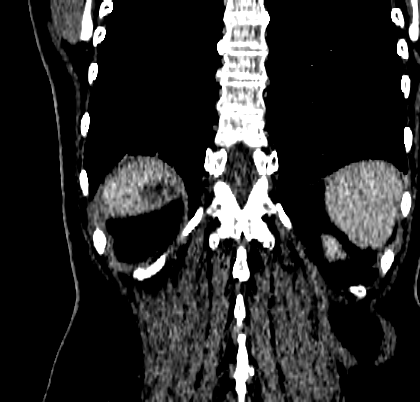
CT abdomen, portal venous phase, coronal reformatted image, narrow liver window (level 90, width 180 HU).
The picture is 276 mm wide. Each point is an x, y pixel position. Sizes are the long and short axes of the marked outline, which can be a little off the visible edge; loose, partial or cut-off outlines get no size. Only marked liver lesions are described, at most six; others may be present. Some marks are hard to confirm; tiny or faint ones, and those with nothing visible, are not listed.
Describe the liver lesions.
Poorly enhancing, hypoattenuating lesion in the right hepatic lobe, about 20 by 12 mm.
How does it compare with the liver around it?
It measures about 45 HU against about 100 HU in the liver around it.